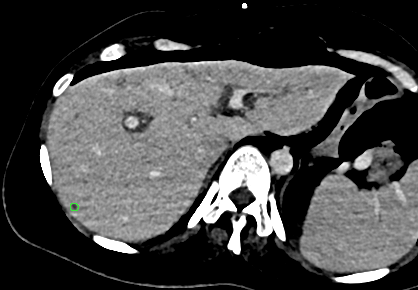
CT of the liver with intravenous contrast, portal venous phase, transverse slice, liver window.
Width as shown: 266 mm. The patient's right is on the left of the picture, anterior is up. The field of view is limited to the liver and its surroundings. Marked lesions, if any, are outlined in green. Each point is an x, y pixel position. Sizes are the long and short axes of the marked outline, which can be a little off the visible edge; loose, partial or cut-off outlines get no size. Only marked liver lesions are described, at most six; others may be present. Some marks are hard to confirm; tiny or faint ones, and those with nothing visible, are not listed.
- Findings: Hypoattenuating focal lesion in the right hepatic lobe, posteriorly, about 4 mm. At this size it is too small to characterize.
- Impression: Hypoattenuating focal lesion in the right hepatic lobe, 4 mm on this slice.